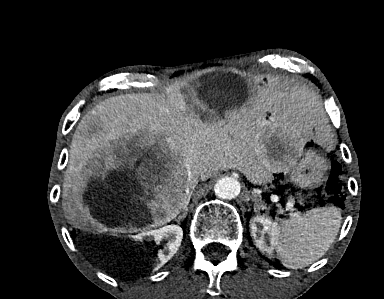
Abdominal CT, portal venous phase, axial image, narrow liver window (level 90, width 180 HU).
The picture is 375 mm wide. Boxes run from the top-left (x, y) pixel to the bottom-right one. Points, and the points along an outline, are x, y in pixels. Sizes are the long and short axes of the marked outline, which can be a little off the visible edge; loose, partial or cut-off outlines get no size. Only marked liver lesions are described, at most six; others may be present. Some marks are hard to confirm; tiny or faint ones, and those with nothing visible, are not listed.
{"findings": "This slice shows four marked areas, which belong to three liver lesions. (1a) Hypoattenuating part, 115 x 93 mm, mostly in the right hepatic lobe, within (79, 129) to (187, 228). (2) Large hypoattenuating, poorly enhancing mass, in the left liver lobe, at (217, 90). It is larger on the slices below. (3) 40 x 34 mm rounded hypoattenuating lesion in the left lobe, within (262, 128) to (298, 166). (1b) Oval faintly hypoattenuating part, 23 x 16 mm, in the right hepatic lobe, within (81, 118) to (101, 137).", "appearance": "Part 1a's attenuation is about 55 HU; the adjacent liver is about 100 HU. It is partially enhancing, ranging from about 20 to 90 HU.", "impression": "Multiple liver lesions in both lobes, up to 11.5 cm here. All are hypoattenuating to the liver."}